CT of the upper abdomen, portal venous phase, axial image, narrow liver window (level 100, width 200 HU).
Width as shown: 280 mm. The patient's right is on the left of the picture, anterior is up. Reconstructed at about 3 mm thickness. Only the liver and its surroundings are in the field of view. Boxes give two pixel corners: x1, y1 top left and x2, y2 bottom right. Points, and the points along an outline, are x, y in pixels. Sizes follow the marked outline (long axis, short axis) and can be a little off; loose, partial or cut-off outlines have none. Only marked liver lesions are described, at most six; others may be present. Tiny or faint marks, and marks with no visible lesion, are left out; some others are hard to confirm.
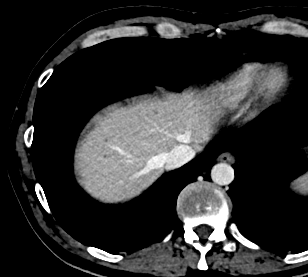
Hypoattenuating lesion in the right liver lobe, about 4 mm. At this size it is too small to characterize. Its bounding box is x1=105 y1=138 x2=108 y2=141.